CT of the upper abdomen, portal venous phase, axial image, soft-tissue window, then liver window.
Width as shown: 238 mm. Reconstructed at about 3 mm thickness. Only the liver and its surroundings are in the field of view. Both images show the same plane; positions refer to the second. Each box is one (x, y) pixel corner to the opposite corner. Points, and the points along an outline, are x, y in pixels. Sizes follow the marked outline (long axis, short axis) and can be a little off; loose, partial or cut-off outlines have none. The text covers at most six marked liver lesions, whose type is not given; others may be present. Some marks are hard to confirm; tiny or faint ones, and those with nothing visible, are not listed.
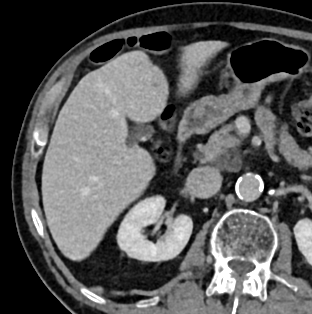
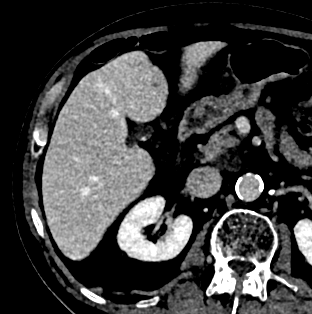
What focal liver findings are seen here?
Hypoattenuating lesion in the liver, about 0.5 cm. At this size it is too small to characterize.
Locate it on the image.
Location on the image: (152, 82) to (158, 87).